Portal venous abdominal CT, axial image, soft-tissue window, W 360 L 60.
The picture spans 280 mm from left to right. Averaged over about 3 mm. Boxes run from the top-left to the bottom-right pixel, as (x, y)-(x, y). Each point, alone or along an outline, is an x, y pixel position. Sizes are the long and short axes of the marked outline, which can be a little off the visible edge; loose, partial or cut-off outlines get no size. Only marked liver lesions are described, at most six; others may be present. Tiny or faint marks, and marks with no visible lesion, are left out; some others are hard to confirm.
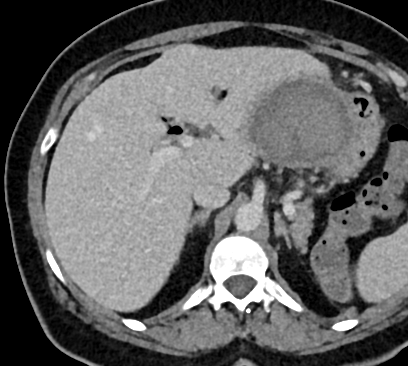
Description: This slice shows a hypoattenuating, poorly enhancing mass mostly in the left hepatic lobe, about 76 by 60 mm. It is hypoattenuating to the liver parenchyma by about 55 HU (55 versus 110 HU). It lies within (242, 74)-(351, 160).
Summary: Hypoattenuating, poorly enhancing mass, 7.6 cm, mostly in the left hepatic lobe.